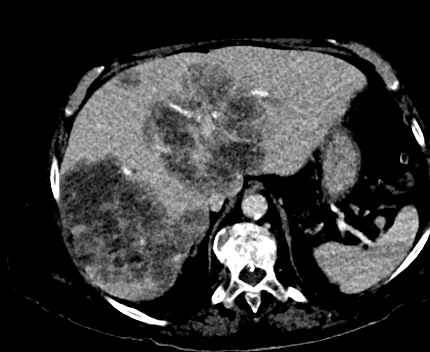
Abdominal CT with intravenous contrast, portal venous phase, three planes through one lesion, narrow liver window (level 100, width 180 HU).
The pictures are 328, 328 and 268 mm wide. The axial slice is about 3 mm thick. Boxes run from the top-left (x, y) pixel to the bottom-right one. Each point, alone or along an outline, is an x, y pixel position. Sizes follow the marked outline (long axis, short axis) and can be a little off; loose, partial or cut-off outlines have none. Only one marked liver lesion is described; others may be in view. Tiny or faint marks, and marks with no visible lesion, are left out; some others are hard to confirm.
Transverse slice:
This slice shows a hypoattenuating lesion in the right liver lobe, anteriorly, about 16 by 13 mm. It measures about 80 HU against about 115 HU in the liver around it. Outline: 128,70 131,70 137,74 139,79 138,84 134,86 124,86 120,83 120,74.
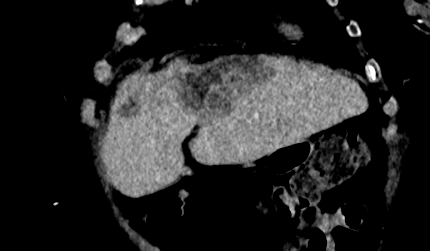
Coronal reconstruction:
17 by 15 mm. Its outline runs through 129,98 136,102 139,106 139,111 134,116 121,116 118,112 120,105 123,104.
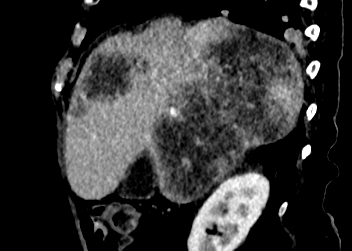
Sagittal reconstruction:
16 by 13 mm. Outline: 78,98 85,102 86,112 82,116 74,117 71,115 70,109 73,102.
Summary: The lesion has a longest axial diameter of 17 mm over all slices, spans 15 mm from top to bottom and holds about 1.5 mL.